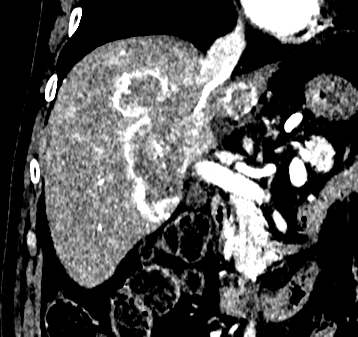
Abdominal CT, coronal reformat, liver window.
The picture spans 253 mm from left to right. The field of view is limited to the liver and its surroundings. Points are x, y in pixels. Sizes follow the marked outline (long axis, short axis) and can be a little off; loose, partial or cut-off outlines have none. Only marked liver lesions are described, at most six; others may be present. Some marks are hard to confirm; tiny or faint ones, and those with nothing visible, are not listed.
Large heterogeneous mass lesion in the liver. Its attenuation is heterogeneous, from about 30 to 110 HU. It may consist of adjoining lesions. Location on the image: (157, 152).